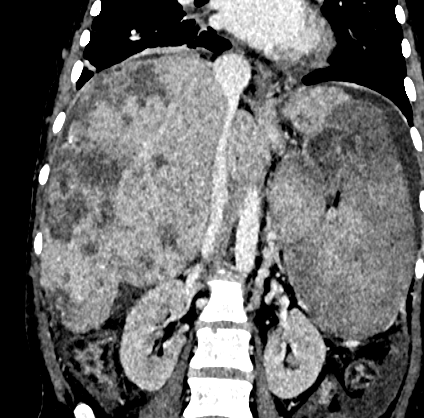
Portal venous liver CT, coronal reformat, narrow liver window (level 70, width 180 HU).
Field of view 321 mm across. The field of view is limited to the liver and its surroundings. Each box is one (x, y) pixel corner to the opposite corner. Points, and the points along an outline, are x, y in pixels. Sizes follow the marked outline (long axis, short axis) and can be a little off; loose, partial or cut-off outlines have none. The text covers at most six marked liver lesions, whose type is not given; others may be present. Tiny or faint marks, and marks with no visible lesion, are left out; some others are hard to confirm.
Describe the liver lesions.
This plane shows at least ten marked areas, which belong to at least eight liver lesions. (1a) Large lobulated hypoattenuating part in the right liver lobe, at (87, 177). (1b) Poorly enhancing, hypoattenuating part in the right hepatic lobe, subcapsular, 75 by 38 mm overall, within (77, 57) to (169, 123). (2) Hypoattenuating mass, in the right lobe, at (64, 307). (3) Ovoid poorly enhancing, hypoattenuating focal lesion, 19 by 13 mm, in the right hepatic lobe, within (159, 226) to (176, 248). (4) Hypoattenuating lesion in the right lobe, at (146, 263). (1c) Hypoattenuating part, in the liver, at (302, 118).
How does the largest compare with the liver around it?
Part 1a is hypoattenuating to the liver parenchyma by about 40 HU (55 versus 95 HU). It is partially enhancing, ranging from about 30 to 90 HU. It could be a cluster of lesions or two adjacent lesions that have merged.